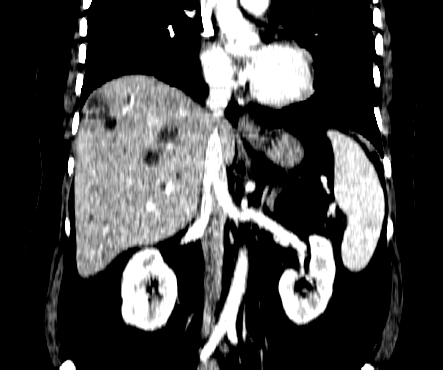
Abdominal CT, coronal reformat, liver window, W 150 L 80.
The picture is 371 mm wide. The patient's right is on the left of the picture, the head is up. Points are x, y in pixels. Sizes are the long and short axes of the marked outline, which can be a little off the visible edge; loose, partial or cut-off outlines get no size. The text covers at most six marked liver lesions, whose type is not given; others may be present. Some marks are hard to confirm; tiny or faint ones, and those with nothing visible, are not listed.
Description: This plane shows three marked liver lesions. (1) Hypoattenuating mass, 34 x 20 mm, in the right lobe, subcapsular, at (100, 109). (2) Round hypoattenuating lesion, 16 x 15 mm, in the right hepatic lobe, at (151, 156). (3) Hypoattenuating lesion, 15 x 13 mm, in the right lobe, at (166, 134). Lesion 1's attenuation is about 45 HU; the adjacent liver is about 95 HU. It is heterogeneous, ranging from about 5 to 75 HU.
Summary: Multiple liver lesions in the right lobe, up to 3.4 cm here. All are hypoattenuating to the liver.